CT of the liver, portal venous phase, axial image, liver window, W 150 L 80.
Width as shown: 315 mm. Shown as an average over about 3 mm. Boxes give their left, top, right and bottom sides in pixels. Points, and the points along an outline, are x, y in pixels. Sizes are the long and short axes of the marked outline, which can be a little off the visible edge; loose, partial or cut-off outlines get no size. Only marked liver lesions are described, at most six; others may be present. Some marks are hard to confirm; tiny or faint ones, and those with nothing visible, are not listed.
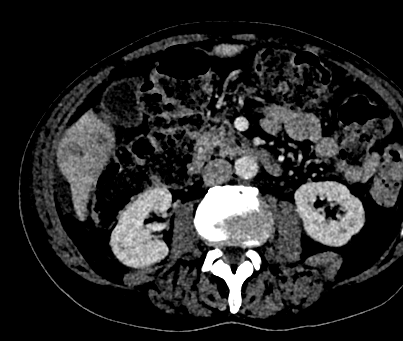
There is a hypoattenuating lesion in the right hepatic lobe. It is larger on the slices above. It measures about 55 HU against about 80 HU in the liver around it. Position: (75, 151).